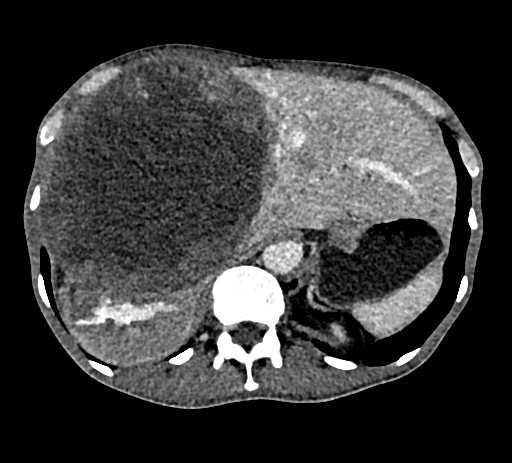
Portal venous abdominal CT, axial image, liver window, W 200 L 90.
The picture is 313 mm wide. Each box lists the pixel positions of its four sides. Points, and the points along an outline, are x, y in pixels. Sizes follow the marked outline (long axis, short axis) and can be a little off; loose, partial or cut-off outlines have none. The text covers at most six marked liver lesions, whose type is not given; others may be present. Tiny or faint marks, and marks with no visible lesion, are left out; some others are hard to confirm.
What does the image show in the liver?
Two focal liver lesions are marked on this slice. (1) Large poorly enhancing, hypoattenuating mass in the liver, at (150, 183). (2) Lesion in the left hepatic lobe, at (307, 159). It is larger on the slices above.
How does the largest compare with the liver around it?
Lesion 1 measures about 40 HU against about 100 HU in the liver around it.